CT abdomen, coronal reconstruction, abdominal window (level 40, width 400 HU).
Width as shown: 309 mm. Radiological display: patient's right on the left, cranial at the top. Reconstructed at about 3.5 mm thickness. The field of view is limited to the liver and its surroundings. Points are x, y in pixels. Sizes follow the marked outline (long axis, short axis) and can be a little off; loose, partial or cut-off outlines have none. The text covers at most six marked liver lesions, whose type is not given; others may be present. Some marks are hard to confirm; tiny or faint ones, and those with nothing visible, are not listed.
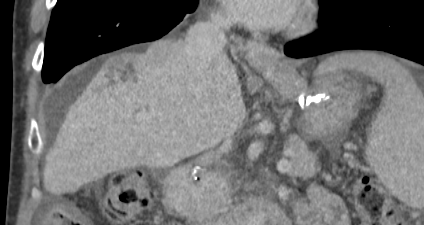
On this image: A hypoattenuating mass is seen in the right liver lobe. It is hypoattenuating to the liver parenchyma by about 35 HU (55 versus 90 HU). It is heterogeneous, ranging from about 20 to 85 HU. Location on the image: (126, 67).
Conclusion: Hypoattenuating mass in the right liver lobe.